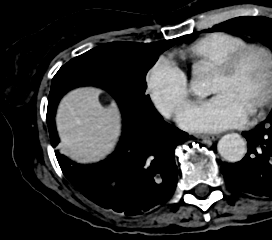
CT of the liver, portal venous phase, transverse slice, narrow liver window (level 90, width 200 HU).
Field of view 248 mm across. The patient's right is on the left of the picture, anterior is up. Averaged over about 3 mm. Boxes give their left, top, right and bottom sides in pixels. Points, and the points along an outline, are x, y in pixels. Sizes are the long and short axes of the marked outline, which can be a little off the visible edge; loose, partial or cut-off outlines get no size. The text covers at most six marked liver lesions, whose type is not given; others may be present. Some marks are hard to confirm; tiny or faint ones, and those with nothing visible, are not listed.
On this image: A hypoattenuating lesion is seen in the right hepatic lobe; it measures about 15 x 12 mm on this slice. It measures about 10 HU against about 110 HU in the liver around it. Its margin is well defined. Position: left=99, top=92, right=111, bottom=107.
IMPRESSION: Hypoattenuating lesion in the right hepatic lobe, 1.5 cm on this slice.